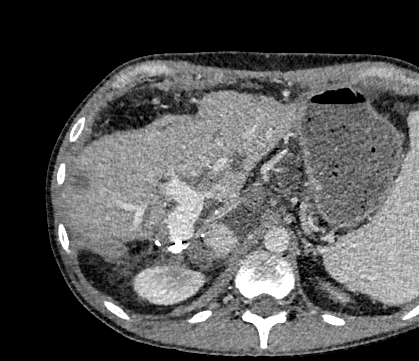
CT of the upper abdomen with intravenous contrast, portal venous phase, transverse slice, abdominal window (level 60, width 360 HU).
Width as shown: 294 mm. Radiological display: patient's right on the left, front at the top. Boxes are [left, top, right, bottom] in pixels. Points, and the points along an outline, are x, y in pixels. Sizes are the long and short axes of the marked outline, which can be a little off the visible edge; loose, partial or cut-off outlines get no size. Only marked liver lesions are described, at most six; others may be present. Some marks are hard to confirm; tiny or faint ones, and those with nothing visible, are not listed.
Description: Two marked liver lesions are seen on this slice. (1) Poorly enhancing, hypoattenuating lesion, in the right lobe, at (79, 180). This slice passes near its lower end. (2) 15 by 11 mm hypoattenuating focal lesion in the liver, within [229, 152, 244, 172]. Lesion 1's attenuation is about 35 HU; the adjacent liver is about 90 HU.
Impression: Multiple liver lesions.